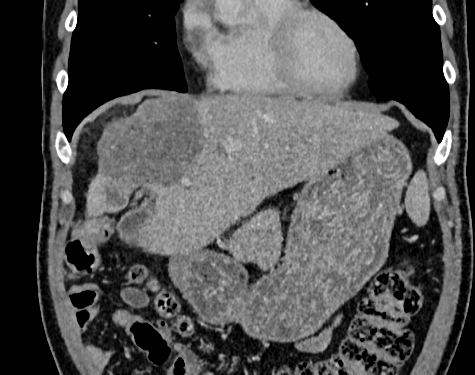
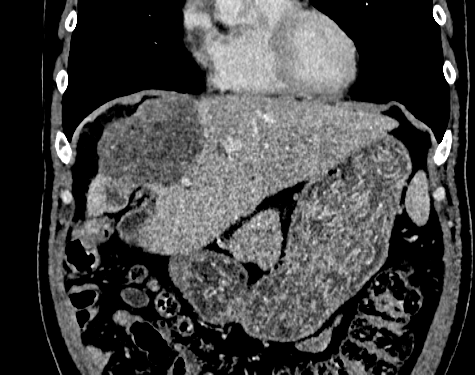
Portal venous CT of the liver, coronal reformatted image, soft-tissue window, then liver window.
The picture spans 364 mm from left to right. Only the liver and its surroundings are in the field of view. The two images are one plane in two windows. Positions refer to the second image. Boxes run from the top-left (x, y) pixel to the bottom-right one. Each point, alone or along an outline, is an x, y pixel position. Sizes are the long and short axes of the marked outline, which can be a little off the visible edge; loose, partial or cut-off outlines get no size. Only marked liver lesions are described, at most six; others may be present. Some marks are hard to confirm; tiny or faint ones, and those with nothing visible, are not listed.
This plane shows a hypoattenuating, poorly enhancing lesion mainly in the right lobe, about 10.3 x 6.1 cm. It is hypoattenuating to the liver parenchyma by about 40 HU (45 versus 85 HU). Position: (100, 97) to (202, 207).